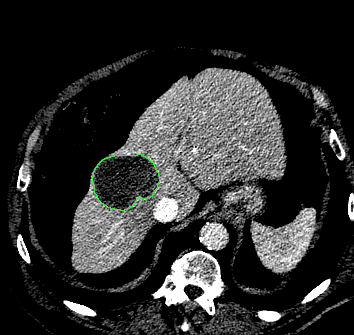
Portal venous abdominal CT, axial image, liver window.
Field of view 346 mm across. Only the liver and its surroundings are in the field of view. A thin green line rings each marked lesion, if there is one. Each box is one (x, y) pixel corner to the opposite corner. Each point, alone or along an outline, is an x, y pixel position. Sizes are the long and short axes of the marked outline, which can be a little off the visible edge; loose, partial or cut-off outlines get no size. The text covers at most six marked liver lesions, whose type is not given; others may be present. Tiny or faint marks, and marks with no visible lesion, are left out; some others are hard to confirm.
On this image: Hypoattenuating mass lesion in the liver, about 6.4 x 5.3 cm. It measures about 30 HU against about 95 HU in the liver around it. It is well defined.
Conclusion: Hypoattenuating mass lesion in the liver, 6.4 cm on this slice.